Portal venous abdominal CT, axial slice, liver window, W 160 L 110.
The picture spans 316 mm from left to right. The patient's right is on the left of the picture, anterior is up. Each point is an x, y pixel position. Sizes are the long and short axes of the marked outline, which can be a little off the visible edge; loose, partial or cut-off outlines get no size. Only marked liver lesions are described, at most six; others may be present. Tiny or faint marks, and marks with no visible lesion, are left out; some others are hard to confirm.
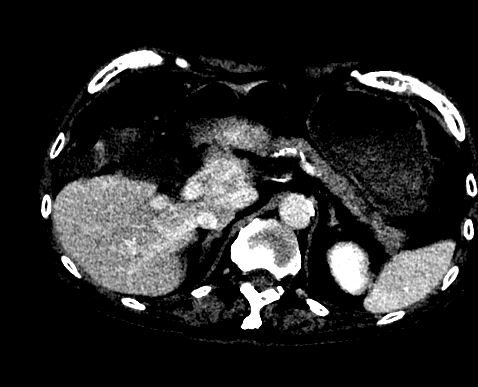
A hyperattenuating mass is seen in the liver. This slice passes near its lower end. Its attenuation is about 145 HU; the adjacent liver is about 115 HU. Location on the image: (230, 186).